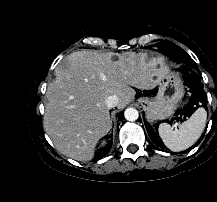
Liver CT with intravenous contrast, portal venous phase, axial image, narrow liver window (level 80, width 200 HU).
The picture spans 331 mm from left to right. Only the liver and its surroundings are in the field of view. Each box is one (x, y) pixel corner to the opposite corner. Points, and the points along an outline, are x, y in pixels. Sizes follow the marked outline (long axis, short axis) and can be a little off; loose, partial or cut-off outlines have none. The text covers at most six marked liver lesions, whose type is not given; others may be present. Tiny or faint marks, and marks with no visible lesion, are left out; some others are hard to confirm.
- Findings: At least five marked liver lesions are seen on this slice. (1) Hypoattenuating, poorly enhancing lesion, in the left lobe, at (148, 57). (2) Round hypoattenuating lesion, in the right hepatic lobe, toward the front, at (65, 65). This slice passes near its upper end. (3) Hypoattenuating focal lesion in the left lobe, at (114, 58). This slice passes near its upper end. (4) Hypoattenuating lesion, 7 mm, in the left liver lobe, within (153, 76) to (156, 79). (5) Hypoattenuating focal lesion, 7 mm, in the left lobe, within (156, 64) to (159, 67). At this size, lesions 4 and 5 are too small to characterize.
- Appearance: Lesion 1's attenuation is about 60 HU; the adjacent liver is about 95 HU.
- Impression: Multiple liver lesions in both lobes. All are hypoattenuating to the liver.